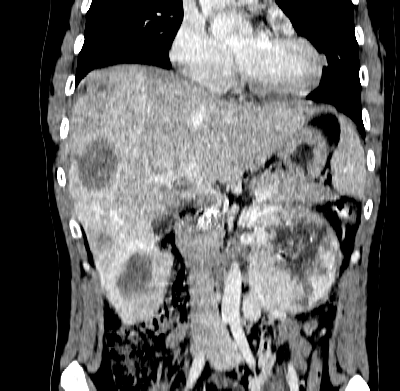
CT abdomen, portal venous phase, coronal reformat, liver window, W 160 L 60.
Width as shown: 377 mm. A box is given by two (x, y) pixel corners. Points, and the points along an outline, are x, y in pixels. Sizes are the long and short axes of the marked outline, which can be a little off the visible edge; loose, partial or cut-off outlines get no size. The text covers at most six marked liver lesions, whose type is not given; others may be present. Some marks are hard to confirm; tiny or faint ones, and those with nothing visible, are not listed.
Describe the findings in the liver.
Three marked liver lesions are seen on this plane. (1) Large lesion in the right hepatic lobe, at (96, 125). (2) Oval poorly enhancing, hypoattenuating lesion, 4.4 x 3.3 cm, in the right lobe, within (117, 253)-(152, 296). (3) Hypoattenuating focal lesion in the right hepatic lobe, at (101, 240). This plane passes near its edge.